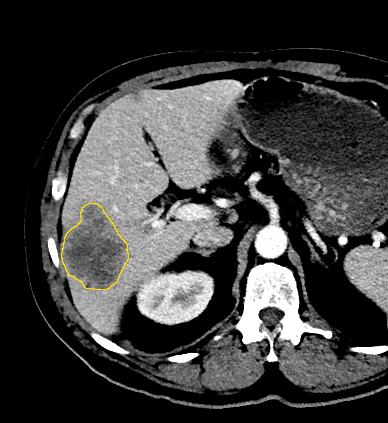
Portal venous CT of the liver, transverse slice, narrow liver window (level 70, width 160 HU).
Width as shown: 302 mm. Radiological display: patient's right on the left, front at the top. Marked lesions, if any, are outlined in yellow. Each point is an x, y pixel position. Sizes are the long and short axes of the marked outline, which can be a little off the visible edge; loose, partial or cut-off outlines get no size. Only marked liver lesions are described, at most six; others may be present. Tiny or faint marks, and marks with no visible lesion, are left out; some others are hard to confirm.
On this image: An ovoid poorly enhancing, hypoattenuating lesion is seen in the right liver lobe; it measures about 67 by 51 mm on this slice. Its attenuation is about 55 HU; the adjacent liver is about 95 HU.
Summary: Ovoid poorly enhancing, hypoattenuating lesion in the right liver lobe, 6.7 cm on this slice.